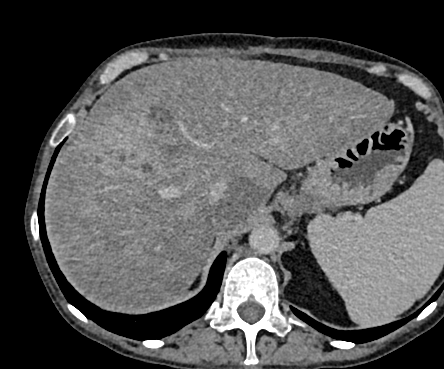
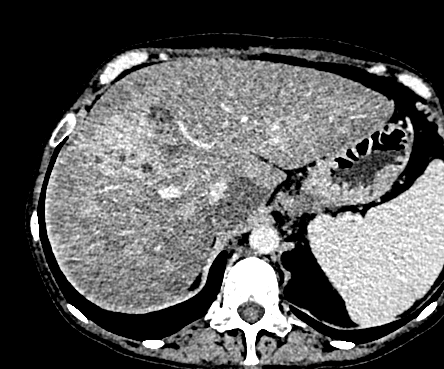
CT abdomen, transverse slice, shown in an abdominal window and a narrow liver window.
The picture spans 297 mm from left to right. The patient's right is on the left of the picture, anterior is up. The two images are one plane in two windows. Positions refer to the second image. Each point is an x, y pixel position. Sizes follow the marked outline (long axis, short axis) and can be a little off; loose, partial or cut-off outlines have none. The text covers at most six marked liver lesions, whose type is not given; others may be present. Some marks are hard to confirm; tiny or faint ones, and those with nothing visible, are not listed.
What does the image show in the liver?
This slice shows at least five marked areas, which belong to at least three liver lesions. (1a) Large part in the liver, at (123, 98). (2a) Hypoattenuating part in the liver, at (242, 196). This slice passes near its upper end. (2b) Heterogeneous part in the right lobe, posteriorly, at (162, 287). This slice passes near its upper end. (3) Mildly hypoattenuating lesion, in the liver, at (193, 257). (1b) 0.7 cm hypoattenuating part in the right liver lobe, at (147, 167).